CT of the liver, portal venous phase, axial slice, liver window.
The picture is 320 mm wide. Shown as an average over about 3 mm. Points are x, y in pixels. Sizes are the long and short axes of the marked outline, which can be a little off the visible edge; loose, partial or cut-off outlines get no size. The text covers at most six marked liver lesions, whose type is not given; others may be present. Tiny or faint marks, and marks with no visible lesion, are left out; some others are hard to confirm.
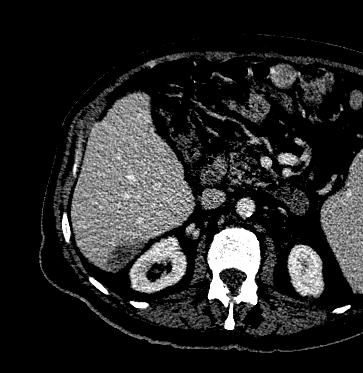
There is a hypoattenuating, poorly enhancing mass lesion in the right lobe, toward the back, subcapsular, measuring about 33 by 17 mm. It is hypoattenuating to the liver parenchyma by about 50 HU (45 versus 95 HU).